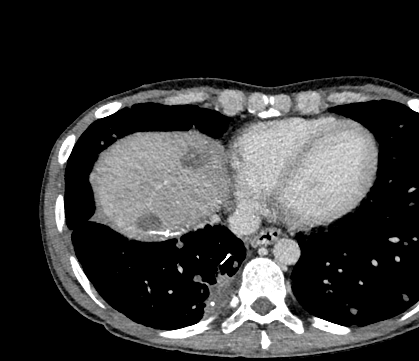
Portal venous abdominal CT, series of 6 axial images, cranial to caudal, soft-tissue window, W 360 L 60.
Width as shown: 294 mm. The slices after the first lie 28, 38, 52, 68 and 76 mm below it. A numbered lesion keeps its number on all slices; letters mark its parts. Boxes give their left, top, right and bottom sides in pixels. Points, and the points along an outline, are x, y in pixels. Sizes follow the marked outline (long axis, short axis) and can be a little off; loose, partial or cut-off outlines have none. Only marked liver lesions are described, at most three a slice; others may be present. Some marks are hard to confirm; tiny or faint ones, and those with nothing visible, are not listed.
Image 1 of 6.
One marked liver lesion appears as two separate parts on this slice. (1a) Hypoattenuating, poorly enhancing part, in the liver, at (196, 158). It is larger on the slices below. (1b) Ovoid hypoattenuating part, in the right lobe, posteriorly, at (149, 222). This slice passes near its upper end. Part 1a is hypoattenuating to the liver parenchyma by about 45 HU (50 versus 95 HU).
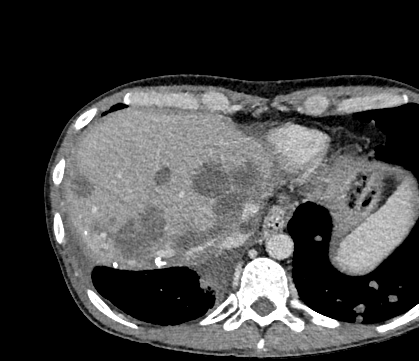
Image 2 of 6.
This slice shows five marked areas, which belong to four liver lesions. (1a) Poorly enhancing, hypoattenuating part, 51 by 41 mm, in the liver, within left=192, top=161, right=264, bottom=223. (1b) Poorly enhancing, hypoattenuating part, 45 by 39 mm, in the right hepatic lobe, posteriorly, within left=108, top=206, right=167, bottom=263. (2) Poorly enhancing, hypoattenuating lesion in the right liver lobe, posteriorly, at (188, 237). Part 1a is hypoattenuating to the liver parenchyma by about 50 HU (40 versus 90 HU).
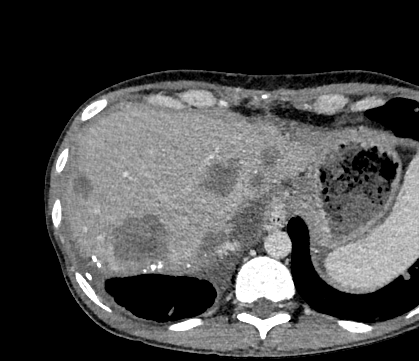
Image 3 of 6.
This slice shows five marked areas, which belong to three liver lesions. (1a) Round hypoattenuating, poorly enhancing part, 45 by 39 mm, in the right lobe, posteriorly, within left=109, top=214, right=172, bottom=268. (1b) Oval poorly enhancing, hypoattenuating part, 32 by 25 mm, in the liver, within left=200, top=159, right=242, bottom=196. (3) 17 by 14 mm hypoattenuating, poorly enhancing lesion in the right liver lobe, within left=73, top=174, right=92, bottom=196. Part 1a measures about 45 HU against about 95 HU in the liver around it.
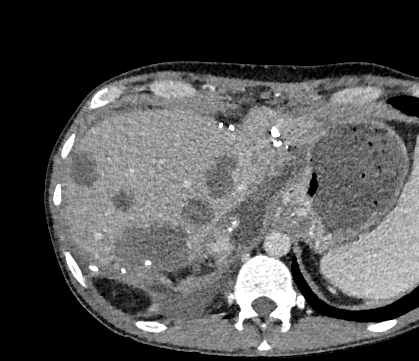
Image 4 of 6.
There are four marked areas on this slice; they are parts of three liver lesions. (1a) Hypoattenuating part, 76 by 37 mm overall, in the right hepatic lobe, outline (192, 198) (206, 199) (212, 208) (213, 217) (204, 226) (186, 228) (188, 257) (181, 265) (170, 269) (161, 268) (151, 263) (146, 263) (139, 267) (128, 267) (120, 260) (116, 255) (114, 243) (126, 227) (132, 224) (151, 223) (183, 226) (182, 209) (187, 201). (1b) Ovoid hypoattenuating part, 33 by 23 mm, in the liver, within left=205, top=156, right=237, bottom=198. (4) Hypoattenuating lesion, 26 by 21 mm, in the right hepatic lobe, within left=68, top=153, right=98, bottom=186. Part 1a measures about 40 HU against about 90 HU in the liver around it. It may consist of adjoining lesions.
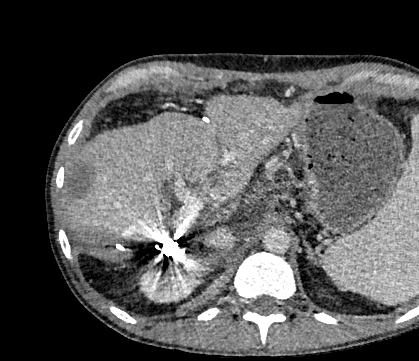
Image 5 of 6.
Two focal liver lesions are marked on this slice. (4) 30 by 20 mm ovoid hypoattenuating, poorly enhancing mass in the right lobe, within left=64, top=160, right=95, bottom=199. (1) Poorly enhancing, hypoattenuating focal lesion in the liver, at (215, 177). It is larger on the slices above. Lesion 4's attenuation is about 45 HU; the adjacent liver is about 90 HU.
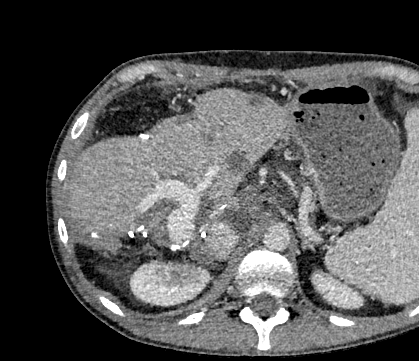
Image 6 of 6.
Three focal liver lesions are marked on this slice. (5) 16 by 16 mm hypoattenuating, poorly enhancing focal lesion in the liver, within left=226, top=151, right=247, bottom=173. (6) Round poorly enhancing, hypoattenuating lesion in the liver, at (210, 136). This slice passes near its upper end. (7) 10 by 8 mm hypoattenuating lesion in the left hepatic lobe, abutting the liver capsule, within left=249, top=95, right=262, bottom=105. Lesion 5 is hypoattenuating to the liver parenchyma by about 65 HU (35 versus 100 HU).
Impression: Ten marked liver lesions are seen on these slices in both lobes.